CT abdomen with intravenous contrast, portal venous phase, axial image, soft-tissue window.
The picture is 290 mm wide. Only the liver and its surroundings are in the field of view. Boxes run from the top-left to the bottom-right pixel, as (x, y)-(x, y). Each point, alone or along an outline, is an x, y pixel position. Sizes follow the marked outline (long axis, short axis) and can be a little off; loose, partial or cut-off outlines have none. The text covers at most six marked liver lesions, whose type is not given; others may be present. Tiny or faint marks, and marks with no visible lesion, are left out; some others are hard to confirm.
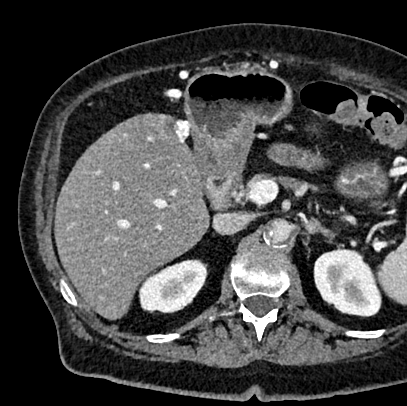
A poorly enhancing, hypoattenuating focal lesion is seen in the liver. It measures about 45 HU against about 80 HU in the liver around it. It lies at (169, 127).